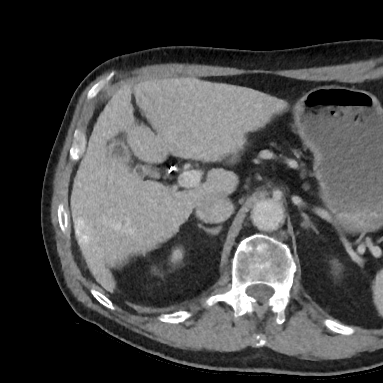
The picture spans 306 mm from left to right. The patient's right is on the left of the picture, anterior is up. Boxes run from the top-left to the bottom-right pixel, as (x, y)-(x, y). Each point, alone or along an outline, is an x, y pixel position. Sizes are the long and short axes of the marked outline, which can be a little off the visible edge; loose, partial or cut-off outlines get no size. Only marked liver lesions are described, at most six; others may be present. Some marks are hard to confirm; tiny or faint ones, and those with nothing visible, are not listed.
CT abdomen, portal venous phase, axial image, abdominal window (level 50, width 400 HU).
There is an ovoid hyperattenuating focal lesion in the right lobe, measuring about 16 x 10 mm. It measures about 140 HU against about 105 HU in the liver around it. Its outline runs through (78, 221) (82, 221) (88, 228) (89, 234) (86, 239) (82, 239) (78, 234).